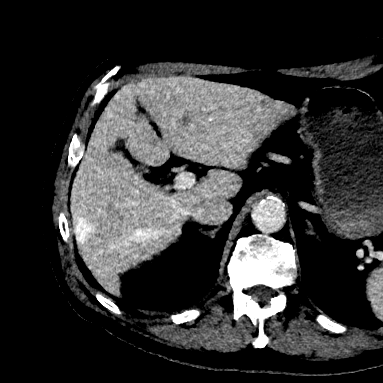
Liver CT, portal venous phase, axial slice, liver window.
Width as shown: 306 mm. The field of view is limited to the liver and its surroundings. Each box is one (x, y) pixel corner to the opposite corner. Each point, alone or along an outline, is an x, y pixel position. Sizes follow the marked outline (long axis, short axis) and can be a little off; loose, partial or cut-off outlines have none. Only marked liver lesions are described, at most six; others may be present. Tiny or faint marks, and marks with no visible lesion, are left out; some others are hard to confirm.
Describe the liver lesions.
This slice shows a hyperattenuating lesion in the right liver lobe.
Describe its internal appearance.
It is hyperattenuating to the liver parenchyma by about 50 HU (150 versus 100 HU).
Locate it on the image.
It lies at (84, 229).